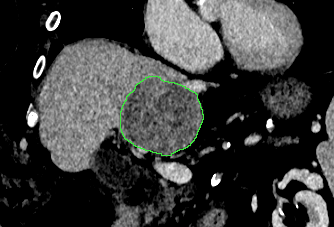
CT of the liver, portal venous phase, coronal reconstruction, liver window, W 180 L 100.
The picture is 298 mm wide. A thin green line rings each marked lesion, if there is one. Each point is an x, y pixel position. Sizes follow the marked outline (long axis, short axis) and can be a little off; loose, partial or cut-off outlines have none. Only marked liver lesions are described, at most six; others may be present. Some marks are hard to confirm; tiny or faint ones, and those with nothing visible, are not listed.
A round hypoattenuating mass lesion is seen in the liver, subcapsular; it measures about 74 by 71 mm on this plane. Its attenuation is about 75 HU; the adjacent liver is about 100 HU.